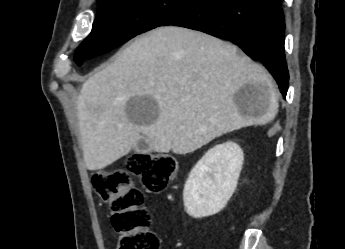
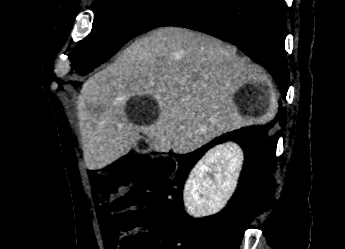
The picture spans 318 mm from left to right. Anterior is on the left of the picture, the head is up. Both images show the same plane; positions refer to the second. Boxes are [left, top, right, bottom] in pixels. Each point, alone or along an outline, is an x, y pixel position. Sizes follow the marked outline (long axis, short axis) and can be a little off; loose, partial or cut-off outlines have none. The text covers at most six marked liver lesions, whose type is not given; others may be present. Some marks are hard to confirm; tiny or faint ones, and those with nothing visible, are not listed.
CT of the liver, portal venous phase, sagittal reformat, shown in an abdominal window and a narrow liver window.
At least four marked liver lesions are seen on this plane. (1) 37 x 35 mm rounded hypoattenuating mass in the right liver lobe, toward the back, within [233, 82, 269, 118]. (2) Rounded hypoattenuating lesion, 33 x 30 mm, in the right lobe, within [125, 94, 159, 125]. (3) Lesion in the right lobe, anteriorly, at (97, 113). This plane passes near its edge. (4) Hypoattenuating lesion in the right lobe, posteriorly, subcapsular, at (238, 53). Lesion 1 is hypoattenuating to the liver parenchyma by about 60 HU (40 versus 100 HU). It is well defined.